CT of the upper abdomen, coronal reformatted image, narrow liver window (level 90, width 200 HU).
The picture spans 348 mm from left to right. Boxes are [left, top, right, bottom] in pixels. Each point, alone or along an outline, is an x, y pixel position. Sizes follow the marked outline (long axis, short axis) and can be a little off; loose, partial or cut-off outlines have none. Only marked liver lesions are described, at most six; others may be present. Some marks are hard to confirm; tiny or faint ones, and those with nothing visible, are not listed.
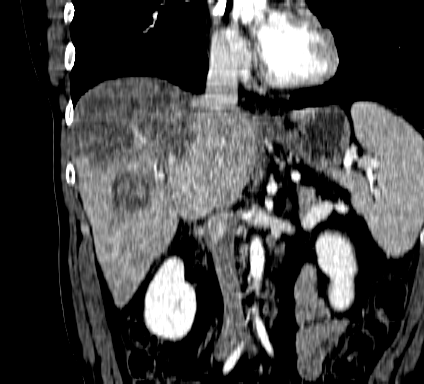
On this image: This plane shows two marked areas that join into one lesion outside it. (1a) Large hypoattenuating part in the right liver lobe, at (165, 126). (1b) Round hypoattenuating part, 3.7 x 3.5 cm, in the right liver lobe, outline 122,171 132,171 133,174 142,174 143,177 147,177 149,183 149,203 146,209 138,209 137,212 119,212 119,210 116,209 115,206 113,206 112,183 115,177 118,177 119,174 122,173. Part 1a measures about 60 HU against about 95 HU in the liver around it. Its outline is notched, as when neighboring lesions touch.